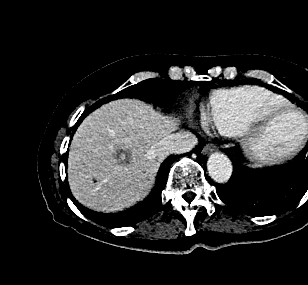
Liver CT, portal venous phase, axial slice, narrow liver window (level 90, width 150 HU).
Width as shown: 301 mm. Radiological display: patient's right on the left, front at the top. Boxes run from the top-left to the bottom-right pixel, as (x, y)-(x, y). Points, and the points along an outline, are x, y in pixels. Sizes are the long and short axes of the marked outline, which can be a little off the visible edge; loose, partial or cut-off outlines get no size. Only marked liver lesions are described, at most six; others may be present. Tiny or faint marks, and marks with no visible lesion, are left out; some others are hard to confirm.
Description: Two focal liver lesions are marked on this slice. (1) 20 by 18 mm round hypoattenuating lesion in the right liver lobe, outline (118, 148) (126, 148) (130, 150) (132, 158) (131, 161) (128, 164) (121, 165) (116, 162) (113, 154) (115, 150). (2) 5 mm hypoattenuating lesion in the right liver lobe, toward the back, within (93, 178)-(96, 182). At this size, lesion 2 is too small to characterize. Lesion 1's attenuation is about 75 HU; the adjacent liver is about 105 HU.
Impression: Multiple liver lesions in the right lobe, up to 2.0 cm here.